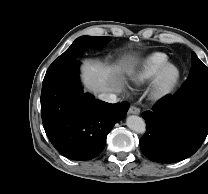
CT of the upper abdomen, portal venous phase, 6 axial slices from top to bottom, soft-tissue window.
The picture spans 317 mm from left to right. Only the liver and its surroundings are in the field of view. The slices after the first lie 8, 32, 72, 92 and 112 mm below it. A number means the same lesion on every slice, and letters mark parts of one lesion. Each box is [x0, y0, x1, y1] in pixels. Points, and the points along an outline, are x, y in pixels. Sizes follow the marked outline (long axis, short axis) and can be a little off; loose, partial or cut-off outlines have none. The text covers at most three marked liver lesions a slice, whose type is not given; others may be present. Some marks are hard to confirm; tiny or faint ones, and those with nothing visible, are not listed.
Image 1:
(1) Rounded hypoattenuating mass mainly in the left lobe, about 32 x 31 mm. It is hypoattenuating to the liver parenchyma by about 25 HU (60 versus 85 HU). It lies within [105, 71, 123, 90].
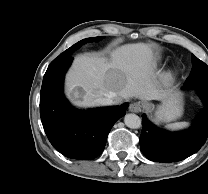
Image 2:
This slice shows at least two marked liver lesions. (1) 39 x 38 mm rounded hypoattenuating mass lesion mainly in the left lobe, within [103, 68, 126, 91]. (2) 25 x 25 mm rounded hypoattenuating, poorly enhancing focal lesion mainly in the right lobe, within [70, 86, 85, 101]. Lesion 1 is hypoattenuating to the liver parenchyma by about 30 HU (70 versus 100 HU).
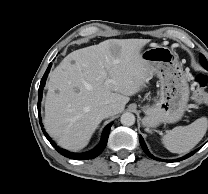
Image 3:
This slice shows four marked liver lesions. (3) Oval hypoattenuating focal lesion, 28 x 20 mm, in the left hepatic lobe, within [109, 41, 121, 57]. (4) Hypoattenuating, poorly enhancing lesion, 12 x 9 mm, in the right lobe, within [73, 87, 79, 92]. (5) 8 mm hypoattenuating lesion in the right hepatic lobe, within [54, 89, 59, 93]. Lesion 5 is too small to characterize. Lesion 3 measures about 70 HU against about 100 HU in the liver around it.
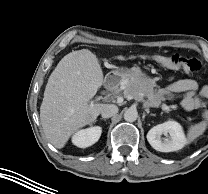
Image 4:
(6) This slice shows an oval hypoattenuating focal lesion in the right lobe. It is larger on the slices above. It measures about 75 HU against about 95 HU in the liver around it. Location on the image: (89, 117).
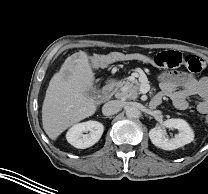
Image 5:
This slice shows two marked liver lesions. (7) Slightly hypoattenuating lesion, in the liver, at (75, 59). (8) Hypoattenuating lesion, 17 x 14 mm, in the right hepatic lobe, within [62, 70, 71, 80]. Lesion 7's attenuation is about 80 HU; the adjacent liver is about 95 HU.
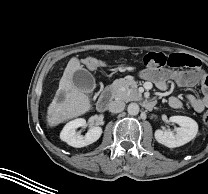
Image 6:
(9) There is a hypoattenuating, poorly enhancing lesion in the right liver lobe. It measures about 40 HU against about 95 HU in the liver around it. Position: (61, 96).
Conclusion: More than 15 liver lesions are marked in the scan in both lobes. The largest spans 37 mm transverse, 38 mm anteroposterior and 28 mm craniocaudal, volume about 20 mL.